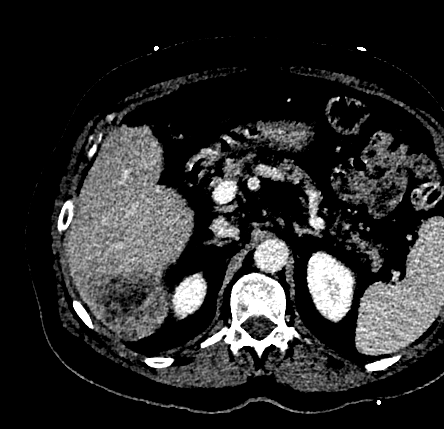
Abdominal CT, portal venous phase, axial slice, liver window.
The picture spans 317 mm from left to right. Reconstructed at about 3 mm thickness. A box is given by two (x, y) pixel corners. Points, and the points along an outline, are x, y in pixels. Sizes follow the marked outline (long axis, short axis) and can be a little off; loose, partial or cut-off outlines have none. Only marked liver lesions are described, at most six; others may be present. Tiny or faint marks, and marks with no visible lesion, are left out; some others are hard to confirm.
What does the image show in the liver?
There is a hypoattenuating lesion in the right lobe, posteriorly.
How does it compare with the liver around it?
Its attenuation is about 40 HU; the adjacent liver is about 75 HU. It enhances only in part, measuring from about 10 to 75 HU.
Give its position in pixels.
It lies at (124, 300).